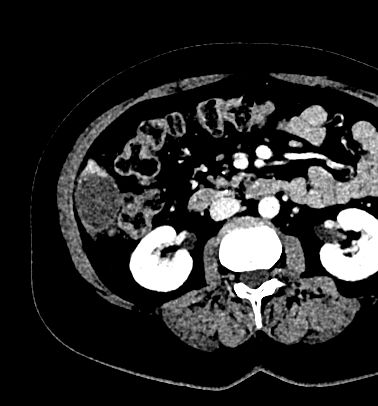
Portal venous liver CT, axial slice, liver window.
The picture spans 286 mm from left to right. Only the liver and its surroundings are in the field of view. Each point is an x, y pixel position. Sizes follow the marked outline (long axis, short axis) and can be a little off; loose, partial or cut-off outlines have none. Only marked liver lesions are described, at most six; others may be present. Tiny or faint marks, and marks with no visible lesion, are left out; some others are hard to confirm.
On this image: There is a lesion in the right lobe, abutting the liver capsule, measuring about 39 by 32 mm.
Impression: Lesion in the right lobe, up to 3.9 cm here.